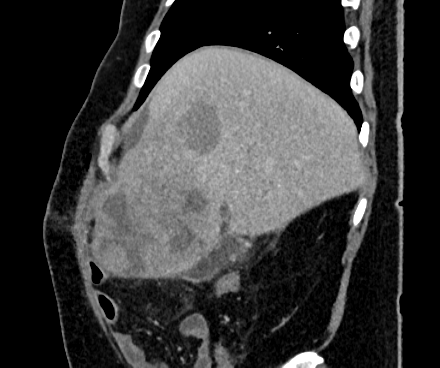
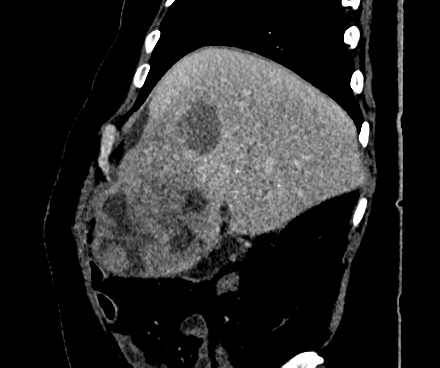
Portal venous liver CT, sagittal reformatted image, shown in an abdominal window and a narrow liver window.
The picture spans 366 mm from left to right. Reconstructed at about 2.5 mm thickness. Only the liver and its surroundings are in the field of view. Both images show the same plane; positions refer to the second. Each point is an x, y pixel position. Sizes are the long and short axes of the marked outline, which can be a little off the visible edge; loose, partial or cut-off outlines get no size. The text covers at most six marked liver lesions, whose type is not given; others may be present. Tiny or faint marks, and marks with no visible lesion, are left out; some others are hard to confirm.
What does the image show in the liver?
There is a large lobulated hypoattenuating mass in the right hepatic lobe.
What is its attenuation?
Its attenuation is about 65 HU; the adjacent liver is about 95 HU. It is partially enhancing, ranging from about 25 to 95 HU. Its outline is notched, as when neighboring lesions touch.
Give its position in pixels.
Position: (159, 222).